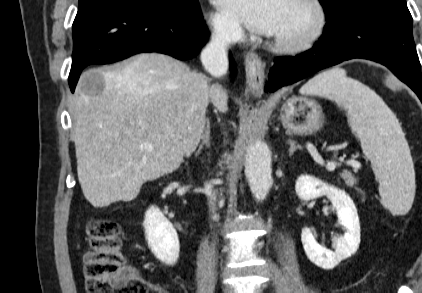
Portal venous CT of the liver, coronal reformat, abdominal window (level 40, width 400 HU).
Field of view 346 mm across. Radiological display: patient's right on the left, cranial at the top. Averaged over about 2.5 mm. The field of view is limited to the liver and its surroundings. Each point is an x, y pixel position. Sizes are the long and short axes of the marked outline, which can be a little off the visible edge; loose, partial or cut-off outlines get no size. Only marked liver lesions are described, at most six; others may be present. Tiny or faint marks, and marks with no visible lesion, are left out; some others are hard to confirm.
FINDINGS: There is a rounded hypoattenuating, poorly enhancing focal lesion in the liver, abutting the liver capsule, measuring about 24 x 23 mm. It is hypoattenuating to the liver parenchyma by about 45 HU (55 versus 100 HU).
IMPRESSION: Rounded hypoattenuating, poorly enhancing focal lesion in the liver, 2.4 cm on this plane.